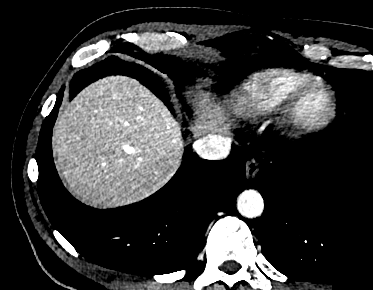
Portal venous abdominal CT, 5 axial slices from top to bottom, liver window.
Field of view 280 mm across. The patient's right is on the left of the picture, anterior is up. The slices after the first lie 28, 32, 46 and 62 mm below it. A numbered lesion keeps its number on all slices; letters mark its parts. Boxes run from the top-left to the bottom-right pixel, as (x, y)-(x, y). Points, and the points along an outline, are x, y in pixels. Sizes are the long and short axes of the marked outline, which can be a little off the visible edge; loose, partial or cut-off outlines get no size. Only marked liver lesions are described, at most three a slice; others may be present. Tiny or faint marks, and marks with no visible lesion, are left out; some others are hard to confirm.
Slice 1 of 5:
No marked lesion here. Liver attenuation is about 115 HU.
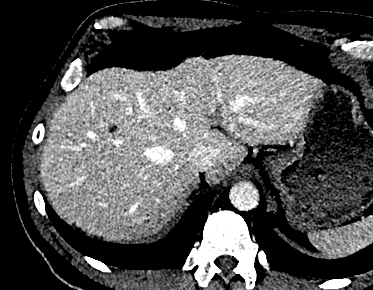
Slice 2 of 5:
(1) Hypoattenuating lesion in the right liver lobe, about 0.7 cm. At this size it is too small to characterize. Location on the image: (109, 125)-(116, 132).
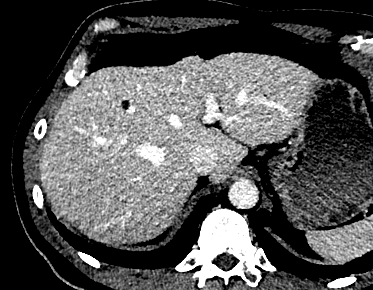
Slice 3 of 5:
(2) There is a hypoattenuating focal lesion in the right lobe, measuring about 0.8 x 0.6 cm. At this size it is too small to characterize. Position: (122, 100)-(128, 109).
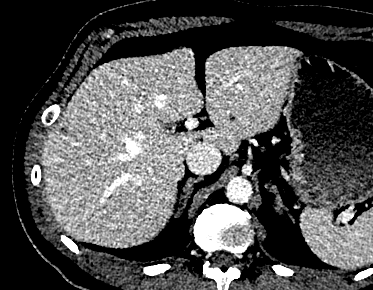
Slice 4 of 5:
This slice shows two marked liver lesions. (3) Hypoattenuating focal lesion, 0.7 cm, in the right liver lobe, within (60, 127)-(68, 134). (4) 0.5 cm hypoattenuating lesion in the left liver lobe, within (230, 116)-(235, 121). At this size, both are too small to characterize.
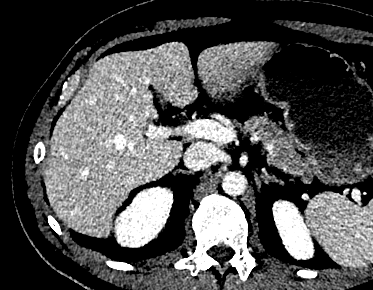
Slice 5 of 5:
No liver lesion is outlined on this slice. The liver measures about 110 HU.
Summary: The scan holds four marked liver lesions.